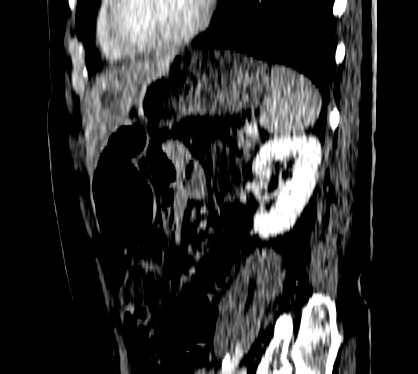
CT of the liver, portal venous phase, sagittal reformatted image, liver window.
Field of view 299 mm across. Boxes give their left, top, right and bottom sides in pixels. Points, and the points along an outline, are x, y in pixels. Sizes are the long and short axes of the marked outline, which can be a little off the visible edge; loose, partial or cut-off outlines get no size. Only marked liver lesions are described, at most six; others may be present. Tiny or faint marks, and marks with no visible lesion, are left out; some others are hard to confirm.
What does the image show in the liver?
A rounded hypoattenuating, poorly enhancing focal lesion is seen in the left lobe; it measures about 18 by 16 mm on this plane.
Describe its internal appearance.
It measures about 50 HU against about 80 HU in the liver around it.
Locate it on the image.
Its edge follows (101, 91) (121, 91) (122, 97) (119, 107) (116, 108) (116, 111) (110, 111) (109, 107) (104, 107) (104, 105) (101, 104).